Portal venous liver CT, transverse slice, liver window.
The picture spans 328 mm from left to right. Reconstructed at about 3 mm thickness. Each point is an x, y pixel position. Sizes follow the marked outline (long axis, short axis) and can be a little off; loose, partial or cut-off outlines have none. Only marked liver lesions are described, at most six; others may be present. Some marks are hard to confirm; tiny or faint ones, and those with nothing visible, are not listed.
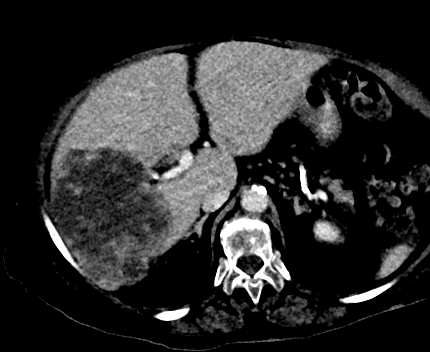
FINDINGS: A hypoattenuating mass is seen in the right hepatic lobe; it measures about 113 by 81 mm on this slice. It is hypoattenuating to the liver parenchyma by about 65 HU (45 versus 110 HU). It is partially enhancing, ranging from about 30 to 80 HU.
Impression: Hypoattenuating mass in the right hepatic lobe, up to 11.3 cm here.